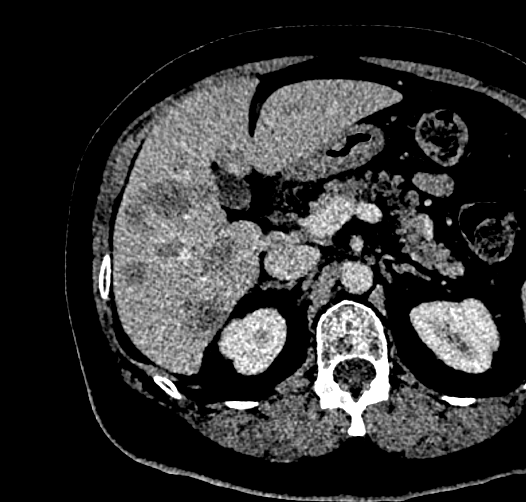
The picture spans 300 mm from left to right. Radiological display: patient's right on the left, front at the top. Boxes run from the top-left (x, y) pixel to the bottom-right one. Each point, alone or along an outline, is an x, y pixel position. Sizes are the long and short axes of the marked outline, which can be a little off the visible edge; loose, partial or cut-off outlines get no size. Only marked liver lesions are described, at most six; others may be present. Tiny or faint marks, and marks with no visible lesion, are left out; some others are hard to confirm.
Abdominal CT with intravenous contrast, portal venous phase, axial image, narrow liver window (level 70, width 160 HU).
Description: There are at least five marked areas on this slice; they are parts of at least four liver lesions. (1a) Hypoattenuating part, in the right lobe, at (169, 199). (2) Hypoattenuating, poorly enhancing lesion, in the right hepatic lobe, at (201, 317). (1b) 24 by 16 mm hypoattenuating part in the right lobe, within (202, 237) to (236, 272). (3) 16 by 14 mm hypoattenuating lesion in the right liver lobe, within (121, 260) to (148, 284). (4) 15 by 10 mm ovoid hypoattenuating lesion in the right hepatic lobe, within (154, 241) to (180, 258). Part 1a is hypoattenuating to the liver parenchyma by about 25 HU (55 versus 80 HU). It may consist of adjoining lesions.
Summary: Multiple liver lesions in the right lobe. All are hypoattenuating to the liver.